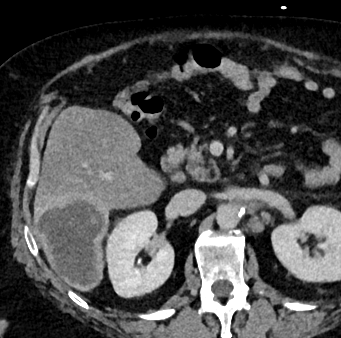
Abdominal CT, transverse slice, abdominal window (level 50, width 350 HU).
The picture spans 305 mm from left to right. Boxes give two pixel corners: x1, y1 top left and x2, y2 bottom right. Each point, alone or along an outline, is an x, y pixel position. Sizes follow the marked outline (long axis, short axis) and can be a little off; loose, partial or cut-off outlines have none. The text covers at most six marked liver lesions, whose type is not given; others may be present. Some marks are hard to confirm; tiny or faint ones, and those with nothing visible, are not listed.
Description: This slice shows a hypoattenuating lesion in the right lobe, about 7.7 x 5.7 cm. Its attenuation is about 20 HU; the adjacent liver is about 70 HU. Outline: 76,201 84,201 92,205 102,215 104,221 102,231 97,238 99,276 95,282 85,285 72,282 59,273 55,267 53,256 48,247 46,239 40,231 38,225 40,218 47,211 56,208 61,209.
Conclusion: Hypoattenuating lesion, 7.7 cm, in the right lobe.